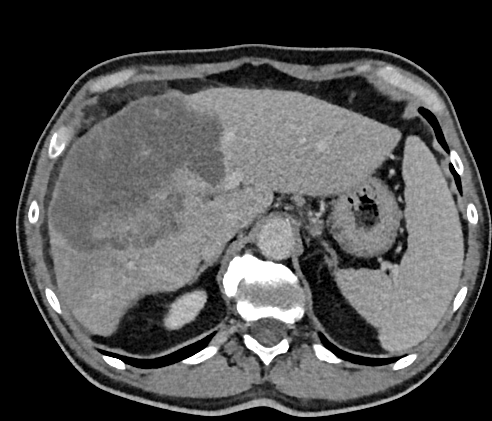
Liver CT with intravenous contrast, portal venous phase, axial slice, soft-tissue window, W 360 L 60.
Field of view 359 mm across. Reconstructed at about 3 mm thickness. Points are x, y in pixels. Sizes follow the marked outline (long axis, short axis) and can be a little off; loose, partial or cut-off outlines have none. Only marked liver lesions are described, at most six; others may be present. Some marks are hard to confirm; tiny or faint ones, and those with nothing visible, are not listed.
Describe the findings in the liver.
This slice shows a large hypoattenuating, poorly enhancing lesion mostly in the right hepatic lobe.
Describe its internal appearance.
Its attenuation is about 35 HU; the adjacent liver is about 85 HU.
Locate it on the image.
It lies at (118, 190).